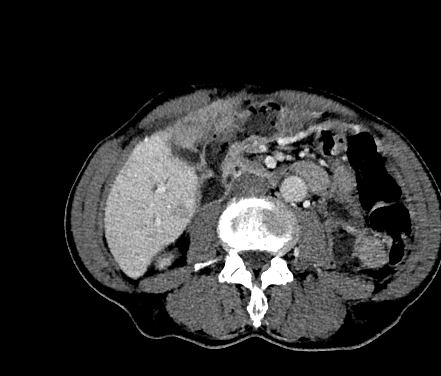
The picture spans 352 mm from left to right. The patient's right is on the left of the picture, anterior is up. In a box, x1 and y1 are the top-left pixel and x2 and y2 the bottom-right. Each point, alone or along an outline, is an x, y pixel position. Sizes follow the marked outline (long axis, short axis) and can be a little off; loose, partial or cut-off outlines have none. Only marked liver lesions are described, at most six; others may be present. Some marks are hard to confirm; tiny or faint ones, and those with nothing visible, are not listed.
Portal venous CT of the liver, axial slice, liver window.
{"findings": "This slice shows a slightly hypoattenuating lesion in the right hepatic lobe, about 13 x 10 mm.", "appearance": "It is hypoattenuating to the liver parenchyma by about 15 HU (85 versus 100 HU).", "position": "Its bounding box is x1=172 y1=204 x2=187 y2=216.", "impression": "Slightly hypoattenuating lesion in the right hepatic lobe, up to 1.3 cm here."}